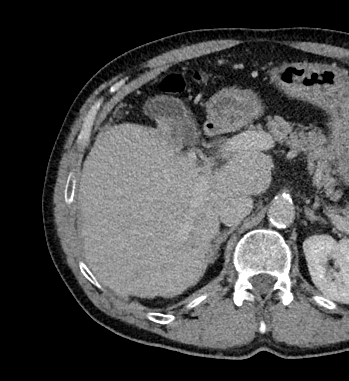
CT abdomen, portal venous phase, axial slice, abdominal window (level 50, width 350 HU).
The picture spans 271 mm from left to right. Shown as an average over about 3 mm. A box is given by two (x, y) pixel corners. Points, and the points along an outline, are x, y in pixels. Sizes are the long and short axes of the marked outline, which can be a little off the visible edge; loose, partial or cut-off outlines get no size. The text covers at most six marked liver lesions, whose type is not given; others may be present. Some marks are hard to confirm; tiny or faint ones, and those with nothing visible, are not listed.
Description: No marked lesion here.